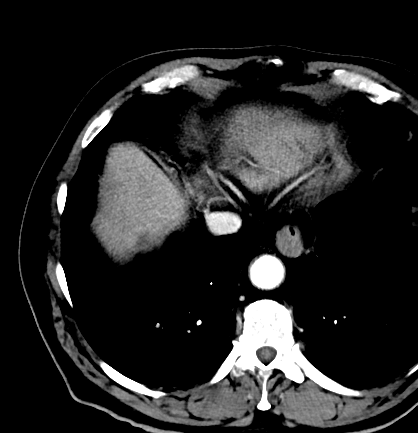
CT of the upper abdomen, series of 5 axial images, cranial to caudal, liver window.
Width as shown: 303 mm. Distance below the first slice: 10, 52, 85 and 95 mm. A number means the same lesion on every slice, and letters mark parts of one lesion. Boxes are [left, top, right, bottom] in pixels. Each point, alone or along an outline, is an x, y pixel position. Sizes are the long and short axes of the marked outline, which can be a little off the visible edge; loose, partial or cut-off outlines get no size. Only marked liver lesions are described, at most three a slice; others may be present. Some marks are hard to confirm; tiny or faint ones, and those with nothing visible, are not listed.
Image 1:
(1) Hypoattenuating lesion in the right lobe. This slice passes near its upper end. Position: (143, 241).
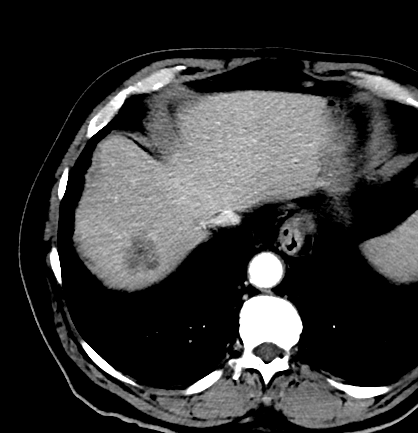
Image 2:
(1) There is a rounded hypoattenuating lesion in the right hepatic lobe, measuring about 29 x 27 mm. Its attenuation is about 50 HU; the adjacent liver is about 80 HU. It lies within [124, 232, 159, 270].
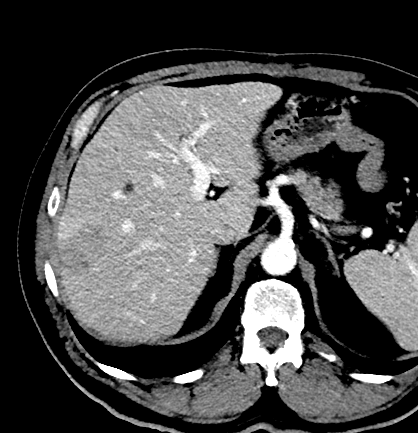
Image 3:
This slice shows two marked liver lesions. (2) Mildly hypoattenuating mass lesion, in the right lobe, at (75, 255). (3) Hypoattenuating lesion, 8 mm, in the right lobe, within [123, 183, 133, 193]. Lesion 3 is too small to characterize. Lesion 2 measures about 75 HU against about 85 HU in the liver around it.
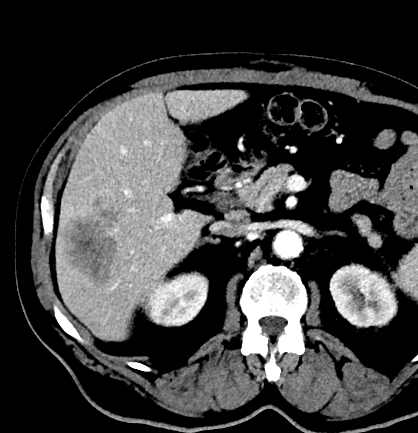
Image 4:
(2) A hypoattenuating lesion is seen in the right hepatic lobe; it measures about 62 x 40 mm on this slice. It is hypoattenuating to the liver parenchyma by about 30 HU (60 versus 90 HU). Its bounding box is [62, 199, 117, 284].
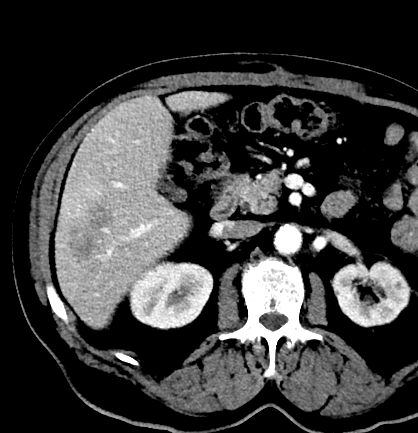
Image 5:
(2) A hypoattenuating lesion is seen in the right lobe. Its attenuation is about 75 HU; the adjacent liver is about 95 HU. It may consist of adjoining lesions. Location on the image: (87, 241).
IMPRESSION: Three marked liver lesions are seen on these slices in the right lobe.